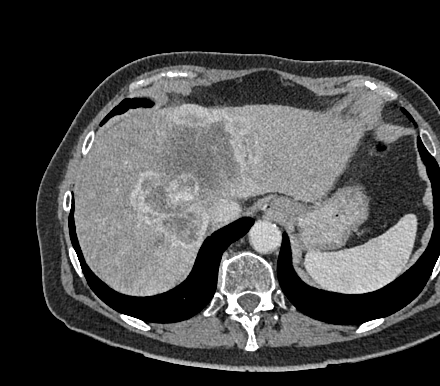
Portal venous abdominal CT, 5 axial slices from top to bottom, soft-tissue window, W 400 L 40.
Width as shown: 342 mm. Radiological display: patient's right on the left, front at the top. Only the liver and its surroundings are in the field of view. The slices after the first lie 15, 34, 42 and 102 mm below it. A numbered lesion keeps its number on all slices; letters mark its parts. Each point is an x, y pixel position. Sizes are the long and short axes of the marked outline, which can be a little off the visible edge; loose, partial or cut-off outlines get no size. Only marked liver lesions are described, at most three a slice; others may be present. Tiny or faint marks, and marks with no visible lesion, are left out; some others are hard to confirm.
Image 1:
(1) A lobulated heterogeneously enhancing mass lesion is seen in the liver; it measures about 10.8 x 7.3 cm overall on this slice. It enhances only in part, measuring from about 20 to 125 HU. It may consist of adjoining lesions.
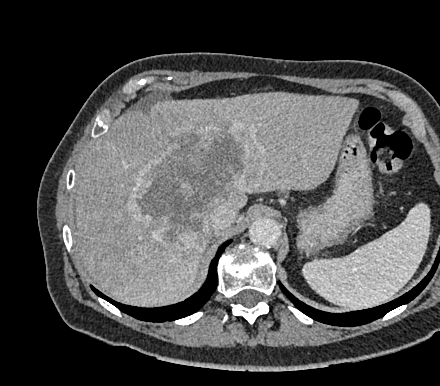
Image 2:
Two focal liver lesions are marked on this slice. (1) Large lobulated hypoattenuating lesion, in the liver, at (178, 190). (2) Hypoattenuating lesion, in the left liver lobe, at (244, 135). Lesion 1 measures about 45 HU against about 85 HU in the liver around it. It is partially enhancing, ranging from about 15 to 105 HU.
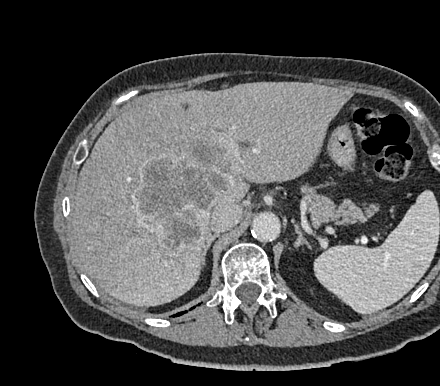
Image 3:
This slice shows two marked liver lesions. (1) Lobulated hypoattenuating mass lesion in the liver, 8.8 x 5.9 cm overall, at (172, 194). (3) Hypoattenuating focal lesion, 0.5 cm, in the liver, at (185, 106). Lesion 3 is too small to characterize. Lesion 1's attenuation is about 55 HU; the adjacent liver is about 85 HU. It is partially enhancing, ranging from about 25 to 100 HU.
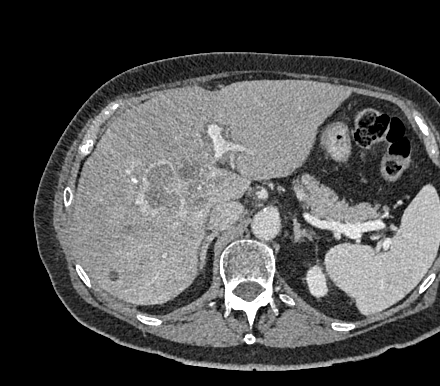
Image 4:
This slice shows four marked areas, which belong to two liver lesions. (1a) Hypoattenuating part, in the liver, at (167, 189). This slice passes near its lower end. (1b) Hypoattenuating part, in the right lobe, at (185, 230). This slice passes near its lower end. (4) 0.8 cm hypoattenuating focal lesion in the right lobe, posteriorly, at (113, 274). At this size, lesion 4 is too small to characterize. Part 1a's attenuation is about 60 HU; the adjacent liver is about 85 HU. It enhances only in part, measuring from about 30 to 110 HU.
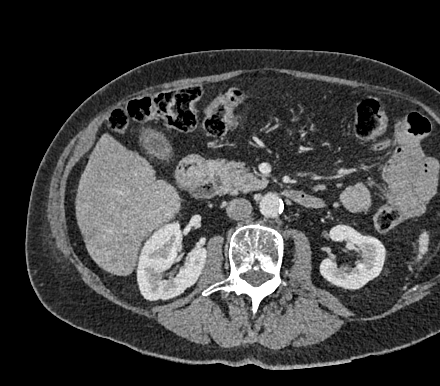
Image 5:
(5) Oval poorly enhancing, hypoattenuating lesion in the right hepatic lobe, about 1.0 x 0.7 cm. It measures about 50 HU against about 80 HU in the liver around it. Position: (91, 234).
Impression: The scan holds five marked liver lesions in both lobes.